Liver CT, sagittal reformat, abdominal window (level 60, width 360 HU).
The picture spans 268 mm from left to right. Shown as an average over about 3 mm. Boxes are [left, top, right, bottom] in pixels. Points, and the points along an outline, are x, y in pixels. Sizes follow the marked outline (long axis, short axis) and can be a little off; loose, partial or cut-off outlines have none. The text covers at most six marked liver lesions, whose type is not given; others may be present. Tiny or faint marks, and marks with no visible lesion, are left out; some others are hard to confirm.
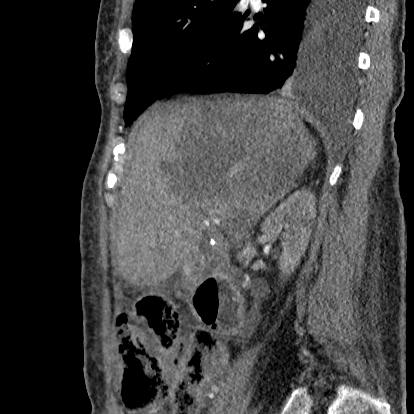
Description: A large lobulated mass lesion is seen mostly in the right hepatic lobe. It could be a cluster of lesions or two adjacent lesions that have merged. It lies at (243, 166).
IMPRESSION: Large lobulated mass lesion mostly in the right hepatic lobe on this plane.